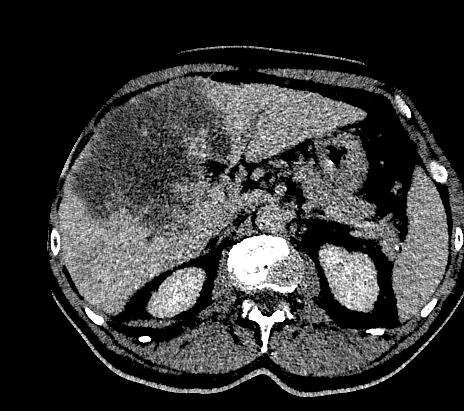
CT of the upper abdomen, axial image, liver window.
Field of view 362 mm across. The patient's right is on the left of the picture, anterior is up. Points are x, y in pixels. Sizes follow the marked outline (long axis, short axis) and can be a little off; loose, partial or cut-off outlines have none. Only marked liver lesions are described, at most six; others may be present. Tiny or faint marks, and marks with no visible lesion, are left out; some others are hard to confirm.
Description: This slice shows a lobulated hypoattenuating mass mainly in the right lobe, about 138 by 96 mm overall. It is hypoattenuating to the liver parenchyma by about 40 HU (35 versus 75 HU). Its outline is notched, as when neighboring lesions touch.
Conclusion: Lobulated hypoattenuating mass mainly in the right lobe, 13.8 cm on this slice.